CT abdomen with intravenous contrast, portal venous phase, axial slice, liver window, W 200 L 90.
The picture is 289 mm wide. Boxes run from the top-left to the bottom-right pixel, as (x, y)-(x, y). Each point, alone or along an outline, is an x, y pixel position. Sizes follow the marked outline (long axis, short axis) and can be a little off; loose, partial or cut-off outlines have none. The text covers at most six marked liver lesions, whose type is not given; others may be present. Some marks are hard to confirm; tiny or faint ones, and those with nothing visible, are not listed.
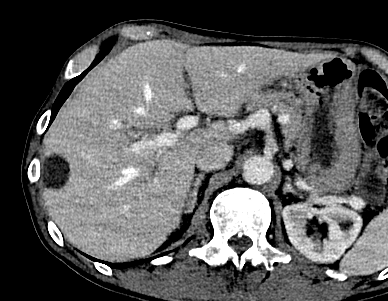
- Findings: A hypoattenuating focal lesion is seen in the right hepatic lobe; it measures about 25 by 21 mm on this slice.
- Appearance: It is hypoattenuating to the liver parenchyma by about 100 HU (15 versus 115 HU). Its margin is well defined.
- Position: Its bounding box is (41, 155)-(68, 188).
- Impression: Hypoattenuating focal lesion, 2.5 cm, in the right hepatic lobe.